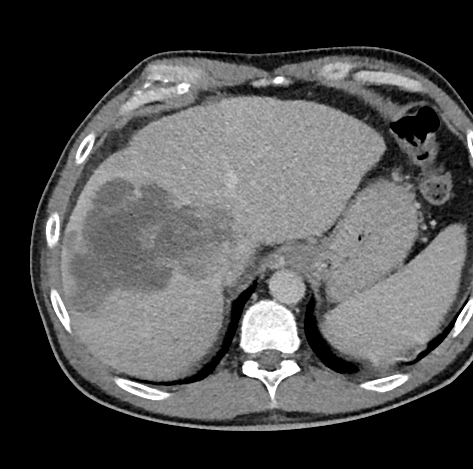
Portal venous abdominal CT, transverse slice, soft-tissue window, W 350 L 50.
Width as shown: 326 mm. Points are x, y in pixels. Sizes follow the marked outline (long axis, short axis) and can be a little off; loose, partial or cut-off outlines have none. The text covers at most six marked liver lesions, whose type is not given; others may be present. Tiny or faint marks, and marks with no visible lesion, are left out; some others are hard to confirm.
- Findings: One marked liver lesion appears as two separate parts on this slice. (1a) Lobulated hypoattenuating part, 128 x 83 mm overall, mostly in the right hepatic lobe, at (133, 238). (1b) Hypoattenuating part, in the right hepatic lobe, at (72, 237).
- Appearance: Part 1a's attenuation is about 30 HU; the adjacent liver is about 85 HU. Its outline is notched, as when neighboring lesions touch.